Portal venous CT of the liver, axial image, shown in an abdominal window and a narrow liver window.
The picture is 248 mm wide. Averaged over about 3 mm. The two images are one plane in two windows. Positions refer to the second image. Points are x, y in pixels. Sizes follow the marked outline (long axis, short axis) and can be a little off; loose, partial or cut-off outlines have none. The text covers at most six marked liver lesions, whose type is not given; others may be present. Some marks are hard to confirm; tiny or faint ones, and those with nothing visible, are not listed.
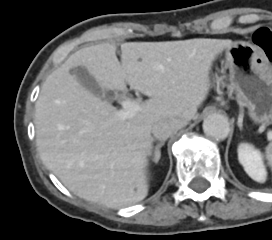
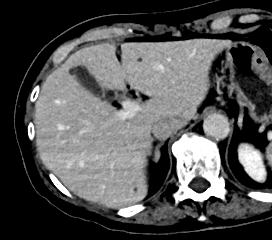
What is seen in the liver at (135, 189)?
Hypoattenuating lesion in the right lobe, toward the back, about 5 mm. It is too small to characterize.
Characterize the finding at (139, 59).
Hypoattenuating lesion in the liver, about 6 mm. It is too small to characterize.